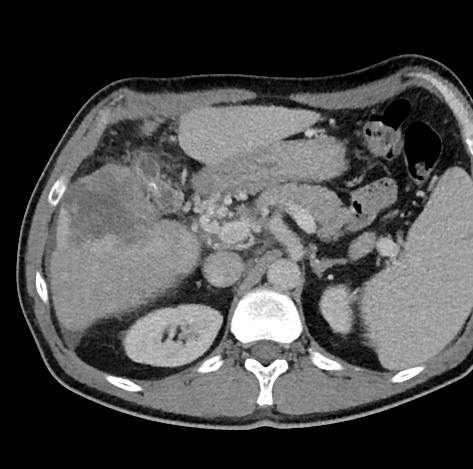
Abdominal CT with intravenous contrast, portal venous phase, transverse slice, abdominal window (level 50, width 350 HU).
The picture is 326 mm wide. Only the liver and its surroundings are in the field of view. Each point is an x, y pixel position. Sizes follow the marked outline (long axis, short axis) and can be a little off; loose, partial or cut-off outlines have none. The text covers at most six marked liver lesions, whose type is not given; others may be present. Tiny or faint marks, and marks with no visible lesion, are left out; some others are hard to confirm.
Findings: This slice shows a large lobulated poorly enhancing, hypoattenuating lesion in the right hepatic lobe. Its attenuation is about 40 HU; the adjacent liver is about 80 HU. Its outline is notched, as when neighboring lesions touch. Position: (112, 203).
Summary: Large lobulated poorly enhancing, hypoattenuating lesion in the right hepatic lobe.